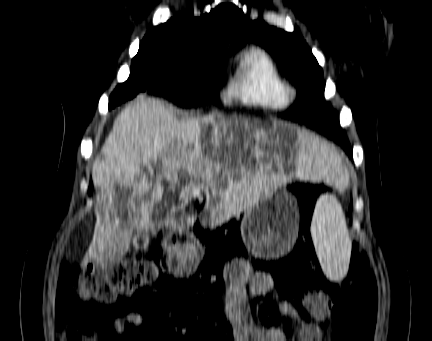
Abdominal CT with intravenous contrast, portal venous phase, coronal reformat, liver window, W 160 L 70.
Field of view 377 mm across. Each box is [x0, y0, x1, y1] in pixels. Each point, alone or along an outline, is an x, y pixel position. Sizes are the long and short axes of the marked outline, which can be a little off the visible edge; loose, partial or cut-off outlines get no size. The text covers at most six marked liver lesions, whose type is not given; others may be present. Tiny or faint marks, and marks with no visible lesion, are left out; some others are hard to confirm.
This plane shows at least three marked areas that join into one lesion outside it. (1a) Large hypoattenuating part mostly in the left hepatic lobe, at (231, 146). (1b) Mildly hypoattenuating part, mostly in the left hepatic lobe, at (175, 147). (1c) Hypoattenuating part, 15 x 13 mm, in the left hepatic lobe, abutting the liver capsule, outline 203,209 211,209 211,211 213,212 213,219 211,220 211,222 208,223 208,225 205,225 205,223 202,222 202,220 199,217. Part 1a measures about 55 HU against about 80 HU in the liver around it. Its outline is notched, as when neighboring lesions touch.